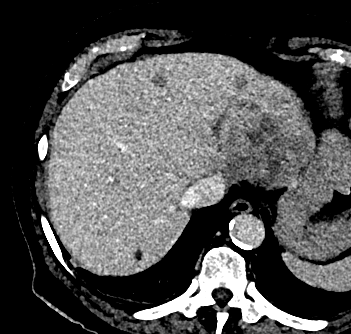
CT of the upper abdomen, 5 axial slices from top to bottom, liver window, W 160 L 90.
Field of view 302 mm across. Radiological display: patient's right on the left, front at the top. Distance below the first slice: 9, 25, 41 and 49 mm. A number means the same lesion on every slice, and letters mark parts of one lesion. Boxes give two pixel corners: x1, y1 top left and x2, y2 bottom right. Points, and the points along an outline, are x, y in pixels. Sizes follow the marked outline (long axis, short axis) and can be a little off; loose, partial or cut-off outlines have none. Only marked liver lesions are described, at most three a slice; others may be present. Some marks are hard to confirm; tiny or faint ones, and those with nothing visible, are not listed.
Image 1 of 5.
Four focal liver lesions are marked on this slice. (1) Large hypoattenuating lesion in the left hepatic lobe, at (251, 141). (2) Rounded hypoattenuating lesion, 13 by 13 mm, in the left lobe, within x1=152 y1=72 x2=166 y2=86. (3) 14 by 12 mm hypoattenuating lesion in the left liver lobe, within x1=234 y1=74 x2=247 y2=89. Lesion 1 measures about 75 HU against about 95 HU in the liver around it.
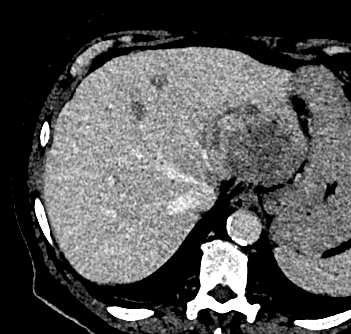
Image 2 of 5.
This slice shows at least three marked liver lesions. (1) Large hypoattenuating mass in the left hepatic lobe, at (251, 143). (4) 17 by 13 mm hypoattenuating focal lesion in the liver, within x1=130 y1=101 x2=145 y2=119. (2) 14 by 12 mm hypoattenuating lesion in the left lobe, within x1=151 y1=75 x2=167 y2=88. Lesion 1 is hypoattenuating to the liver parenchyma by about 30 HU (70 versus 100 HU).
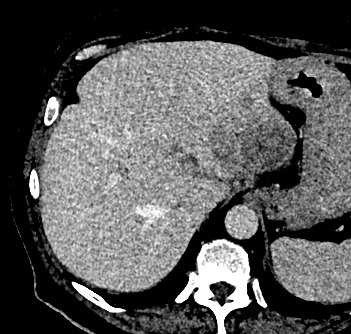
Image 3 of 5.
This slice shows three marked areas, which belong to two liver lesions. (1) 77 by 65 mm hypoattenuating mass lesion in the left hepatic lobe, subcapsular, within x1=207 y1=96 x2=295 y2=172. (5a) Hypoattenuating part, in the liver, at (188, 161). (5b) Hypoattenuating part, in the liver, at (175, 149). Lesion 1 measures about 75 HU against about 100 HU in the liver around it.
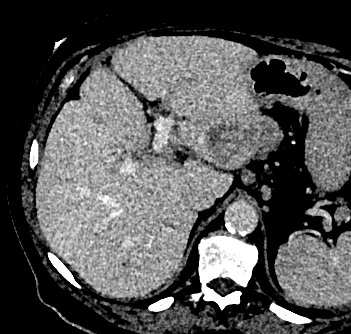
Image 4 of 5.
(1) This slice shows a hypoattenuating lesion in the left liver lobe, subcapsular, about 65 by 37 mm. It measures about 80 HU against about 100 HU in the liver around it. It lies within x1=206 y1=118 x2=280 y2=163.
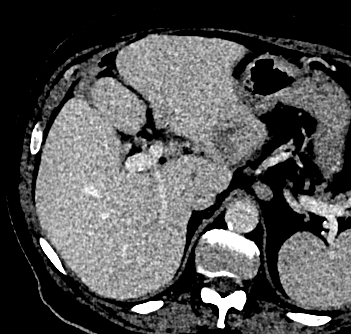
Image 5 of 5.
Two focal liver lesions are marked on this slice. (1) Mildly hypoattenuating mass lesion in the left liver lobe, at (233, 139). This slice passes near its lower end. (6) Hypoattenuating focal lesion, in the liver, at (193, 175). It is larger on the slices below. Lesion 1's attenuation is about 85 HU; the adjacent liver is about 100 HU.
IMPRESSION: Seven marked liver lesions are seen on these slices in both lobes.